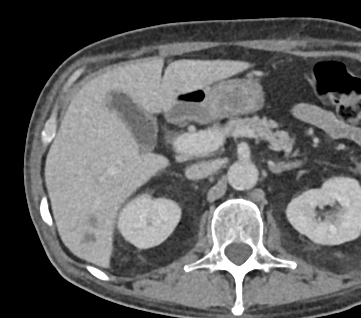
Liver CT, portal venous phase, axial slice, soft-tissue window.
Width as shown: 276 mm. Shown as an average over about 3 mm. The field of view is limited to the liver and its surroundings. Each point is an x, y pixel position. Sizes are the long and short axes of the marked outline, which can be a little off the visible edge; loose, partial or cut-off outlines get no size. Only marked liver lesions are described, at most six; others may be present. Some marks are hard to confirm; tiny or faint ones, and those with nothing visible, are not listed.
This slice shows two marked liver lesions. (1) Hypoattenuating lesion, 1.0 x 0.8 cm, in the right lobe, toward the back, at (89, 238). (2) Hypoattenuating lesion, 0.8 x 0.6 cm, in the right lobe, posteriorly, at (93, 221). Lesion 1 is hypoattenuating to the liver parenchyma by about 60 HU (40 versus 100 HU). It is well defined.